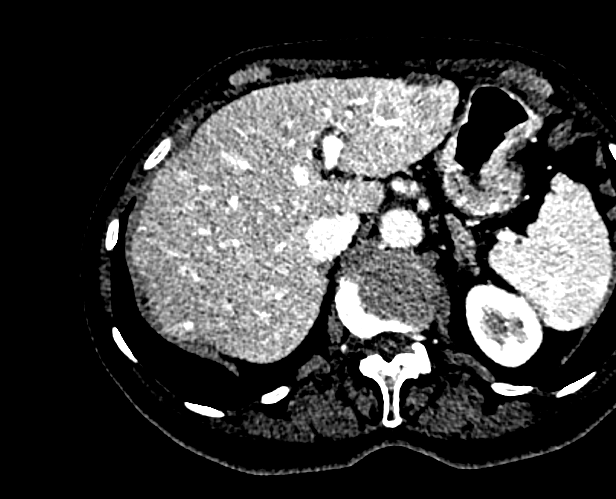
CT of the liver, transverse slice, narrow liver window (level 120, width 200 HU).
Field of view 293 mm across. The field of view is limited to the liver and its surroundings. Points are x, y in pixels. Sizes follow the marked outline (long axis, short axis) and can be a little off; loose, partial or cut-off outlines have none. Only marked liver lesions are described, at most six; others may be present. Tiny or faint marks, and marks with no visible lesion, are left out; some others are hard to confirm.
{"findings": "One marked liver lesion appears as two separate parts on this slice. (1a) Part, in the left liver lobe, at (425, 105). (1b) Hypoattenuating part, 1.5 x 0.6 cm, in the left lobe, subcapsular, at (421, 79)."}